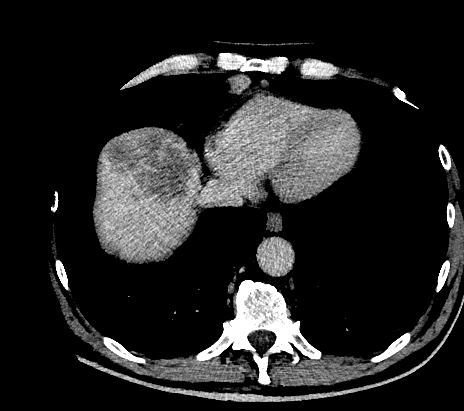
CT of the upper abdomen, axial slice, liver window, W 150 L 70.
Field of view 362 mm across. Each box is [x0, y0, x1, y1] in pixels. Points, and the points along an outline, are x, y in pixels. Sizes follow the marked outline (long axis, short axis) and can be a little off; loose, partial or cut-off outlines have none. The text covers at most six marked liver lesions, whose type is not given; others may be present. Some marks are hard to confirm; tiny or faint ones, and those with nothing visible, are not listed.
{"findings": "A large hypoattenuating lesion is seen mostly in the right hepatic lobe, subcapsular. This slice passes near its upper end.", "appearance": "Its attenuation is about 60 HU; the adjacent liver is about 85 HU.", "position": "It lies at (164, 168).", "impression": "Large hypoattenuating lesion mostly in the right hepatic lobe on this slice."}